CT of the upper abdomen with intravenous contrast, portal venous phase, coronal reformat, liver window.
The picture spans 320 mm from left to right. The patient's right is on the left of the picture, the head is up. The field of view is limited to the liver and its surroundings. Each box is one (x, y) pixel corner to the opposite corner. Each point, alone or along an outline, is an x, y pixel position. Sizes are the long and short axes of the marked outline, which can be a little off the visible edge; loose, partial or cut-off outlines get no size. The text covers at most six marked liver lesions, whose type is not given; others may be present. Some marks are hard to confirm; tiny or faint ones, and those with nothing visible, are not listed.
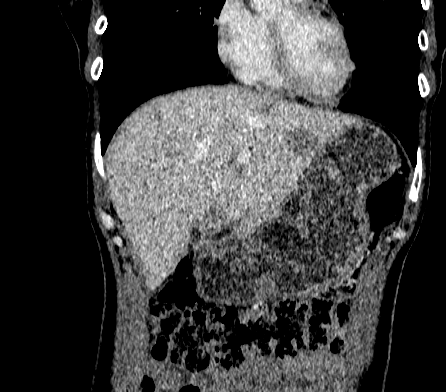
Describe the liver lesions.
This plane shows at least three marked liver lesions. (1) 2.4 x 2.0 cm round hypoattenuating lesion in the left liver lobe, within (285, 127) to (317, 154). (2) Mildly hypoattenuating focal lesion, in the liver, at (216, 215). (3) Hypoattenuating lesion in the left hepatic lobe, at (267, 105). Only its margin lies in this plane.
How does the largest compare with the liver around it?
Lesion 1's attenuation is about 70 HU; the adjacent liver is about 100 HU.